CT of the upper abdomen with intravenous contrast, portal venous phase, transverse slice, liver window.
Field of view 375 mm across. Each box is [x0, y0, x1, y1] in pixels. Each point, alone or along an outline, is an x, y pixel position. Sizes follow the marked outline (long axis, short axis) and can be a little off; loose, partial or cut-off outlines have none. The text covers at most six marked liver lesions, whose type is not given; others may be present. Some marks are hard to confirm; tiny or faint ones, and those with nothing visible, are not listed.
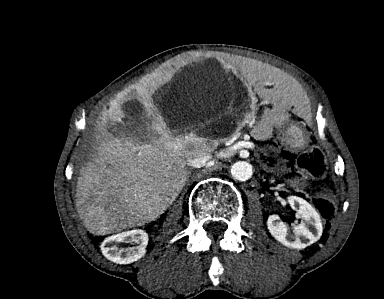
- Findings: This slice shows at least two marked liver lesions. (1) Hypoattenuating mass lesion, 100 by 80 mm, mainly in the left lobe, within [152, 56, 251, 139]. (2) Hypoattenuating mass, 55 by 50 mm, mostly in the right hepatic lobe, within [105, 90, 159, 143].
- Appearance: Lesion 1 is hypoattenuating to the liver parenchyma by about 55 HU (40 versus 95 HU). It enhances only in part, measuring from about 30 to 90 HU. It is well circumscribed.
- Impression: Multiple liver lesions in both lobes, up to 10.0 cm here.